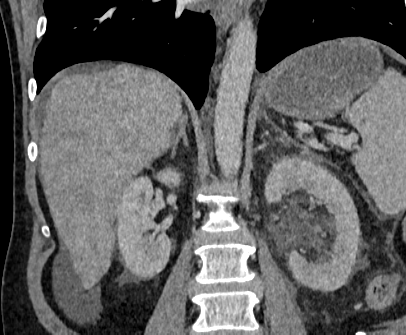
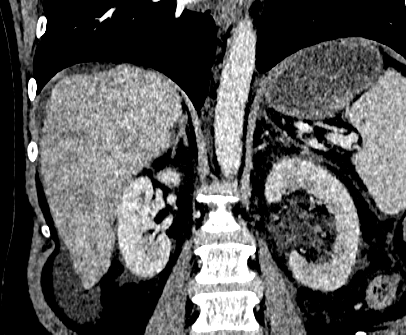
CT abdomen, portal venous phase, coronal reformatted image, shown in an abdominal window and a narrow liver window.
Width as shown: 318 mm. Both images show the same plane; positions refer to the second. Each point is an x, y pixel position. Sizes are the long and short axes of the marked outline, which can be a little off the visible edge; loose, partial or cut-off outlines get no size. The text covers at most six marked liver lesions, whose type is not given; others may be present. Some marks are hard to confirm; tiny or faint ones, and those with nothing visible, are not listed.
FINDINGS: There is a faintly hypoattenuating lesion in the right lobe. It measures about 55 HU against about 65 HU in the liver around it. Position: (74, 199).
Summary: Faintly hypoattenuating lesion in the right lobe on this plane.